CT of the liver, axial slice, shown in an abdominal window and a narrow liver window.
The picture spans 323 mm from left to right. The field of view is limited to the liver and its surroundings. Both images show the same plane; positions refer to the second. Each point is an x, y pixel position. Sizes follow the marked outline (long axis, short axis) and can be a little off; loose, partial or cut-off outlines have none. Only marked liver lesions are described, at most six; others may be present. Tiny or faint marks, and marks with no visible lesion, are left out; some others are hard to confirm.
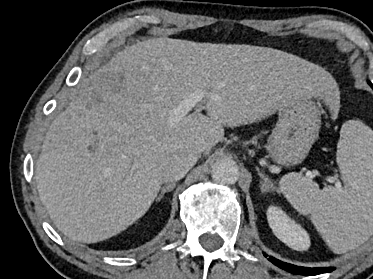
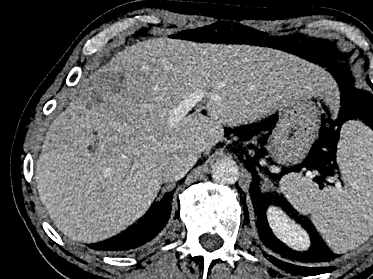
FINDINGS: This slice shows two marked liver lesions. (1) Slightly hypoattenuating lesion, mainly in the right lobe, at (94, 92). (2) Hypoattenuating lesion, in the right liver lobe, at (92, 148). Lesion 1 is hypoattenuating to the liver parenchyma by about 10 HU (65 versus 75 HU).
Impression: Two liver lesions in the right lobe on this slice.